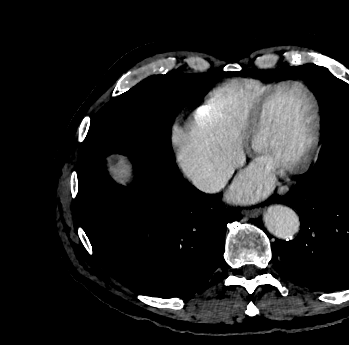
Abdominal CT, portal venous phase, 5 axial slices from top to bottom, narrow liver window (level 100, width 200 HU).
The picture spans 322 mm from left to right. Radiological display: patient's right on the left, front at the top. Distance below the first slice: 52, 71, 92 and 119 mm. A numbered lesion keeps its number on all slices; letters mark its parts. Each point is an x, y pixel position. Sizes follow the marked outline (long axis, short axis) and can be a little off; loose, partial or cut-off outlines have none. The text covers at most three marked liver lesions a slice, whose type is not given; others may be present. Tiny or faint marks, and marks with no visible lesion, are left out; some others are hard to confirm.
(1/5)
(1) A hypoattenuating focal lesion is seen in the right hepatic lobe. This slice passes near its upper end. Position: (114, 161).
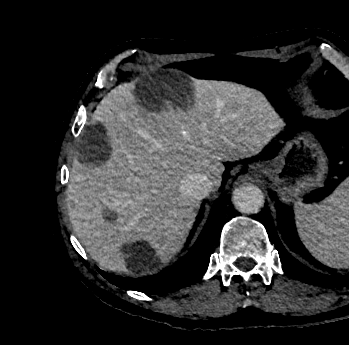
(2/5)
Four focal liver lesions are marked on this slice. (2) 58 by 42 mm oval poorly enhancing, hypoattenuating mass lesion in the liver, abutting the liver capsule, at (159, 90). (3) 42 by 35 mm round hypoattenuating, poorly enhancing lesion in the right hepatic lobe, at (92, 147). (4) 41 by 32 mm hypoattenuating lesion in the right lobe, toward the back, subcapsular, at (140, 258). Lesion 2's attenuation is about 45 HU; the adjacent liver is about 105 HU.
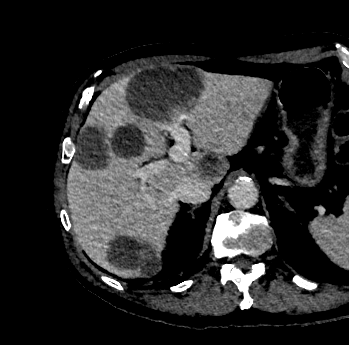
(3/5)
Four focal liver lesions are marked on this slice. (2) 74 by 55 mm ovoid poorly enhancing, hypoattenuating mass lesion in the liver, at (158, 92). (3) Lobulated hypoattenuating, poorly enhancing lesion, 68 by 42 mm overall, in the right hepatic lobe, at (93, 147). (4) Ovoid hypoattenuating, poorly enhancing lesion, 52 by 33 mm, in the right lobe, toward the back, at (126, 253). Lesion 2's attenuation is about 40 HU; the adjacent liver is about 105 HU.
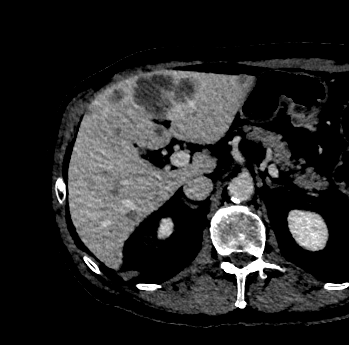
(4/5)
There are five marked areas on this slice; they are parts of four liver lesions. (2a) 57 by 42 mm hypoattenuating, poorly enhancing part in the liver, at (156, 92). (2b) 14 by 11 mm hypoattenuating part in the right hepatic lobe, toward the front, at (117, 95). (5) 10 by 8 mm hypoattenuating lesion in the right liver lobe, at (131, 215). Part 2a's attenuation is about 55 HU; the adjacent liver is about 110 HU.
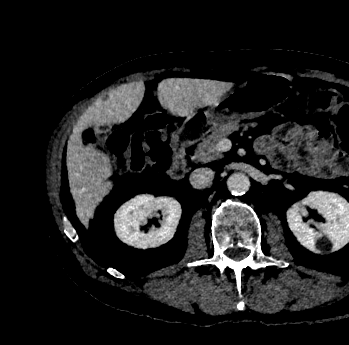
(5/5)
(6) This slice shows a hypoattenuating lesion in the right liver lobe, toward the front, about 7 by 5 mm. At this size it is too small to characterize. Position: (104, 97).
Impression: The scan holds more than 15 marked liver lesions in both lobes. The largest is 8.9 x 5.6 x 7.1 cm in extent (transverse x anteroposterior x craniocaudal), about 120 mL.